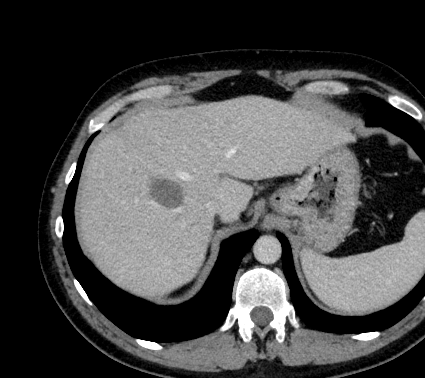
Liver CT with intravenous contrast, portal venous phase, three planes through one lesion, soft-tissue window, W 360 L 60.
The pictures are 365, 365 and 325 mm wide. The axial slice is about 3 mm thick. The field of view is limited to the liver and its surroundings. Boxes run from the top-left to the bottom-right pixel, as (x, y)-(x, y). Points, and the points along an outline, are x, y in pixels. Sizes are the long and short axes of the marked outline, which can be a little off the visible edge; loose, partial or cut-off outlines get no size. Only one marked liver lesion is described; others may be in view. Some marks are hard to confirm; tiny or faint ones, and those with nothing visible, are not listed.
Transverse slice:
There is an oval hypoattenuating, poorly enhancing mass lesion mainly in the right lobe, measuring about 32 x 23 mm. It measures about 40 HU against about 110 HU in the liver around it. Position: (149, 179)-(183, 207).
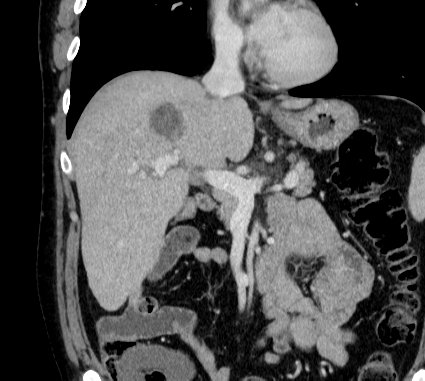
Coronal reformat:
34 x 29 mm. Position: (149, 102)-(184, 140).
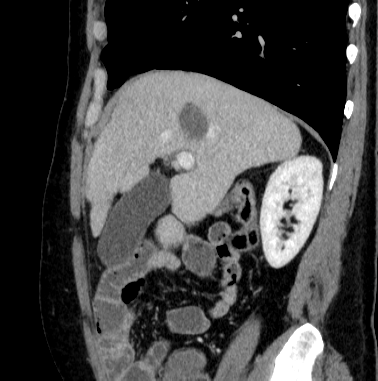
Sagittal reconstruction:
34 x 24 mm. Position: (179, 102)-(207, 140).
IMPRESSION: The lesion has a longest axial diameter of 32 mm over all slices, spans 33 mm from top to bottom and holds about 12 mL.